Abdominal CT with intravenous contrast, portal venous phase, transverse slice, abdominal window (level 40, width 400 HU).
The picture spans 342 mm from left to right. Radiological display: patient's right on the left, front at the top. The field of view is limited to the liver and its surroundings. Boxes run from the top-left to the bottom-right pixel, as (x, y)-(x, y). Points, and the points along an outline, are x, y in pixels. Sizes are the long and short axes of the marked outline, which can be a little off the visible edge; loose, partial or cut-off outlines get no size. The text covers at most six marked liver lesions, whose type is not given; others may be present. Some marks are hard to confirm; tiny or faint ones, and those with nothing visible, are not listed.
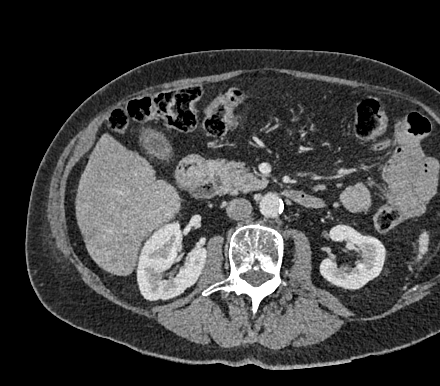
There is an oval hypoattenuating, poorly enhancing lesion in the right hepatic lobe, measuring about 10 x 7 mm. Its attenuation is about 50 HU; the adjacent liver is about 80 HU. It lies within (85, 229)-(97, 239).